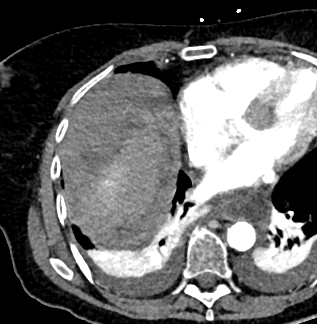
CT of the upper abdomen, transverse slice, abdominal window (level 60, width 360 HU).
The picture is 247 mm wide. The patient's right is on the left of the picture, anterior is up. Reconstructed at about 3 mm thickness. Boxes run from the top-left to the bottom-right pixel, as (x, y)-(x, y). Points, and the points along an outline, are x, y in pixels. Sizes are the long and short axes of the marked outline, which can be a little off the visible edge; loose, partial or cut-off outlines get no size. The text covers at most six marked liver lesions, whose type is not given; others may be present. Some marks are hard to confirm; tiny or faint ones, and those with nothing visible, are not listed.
Large lesion mostly in the right hepatic lobe. Location on the image: (125, 193).